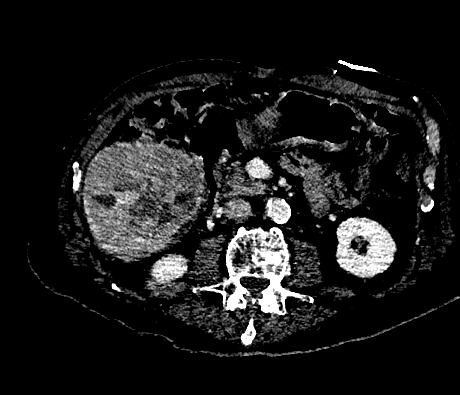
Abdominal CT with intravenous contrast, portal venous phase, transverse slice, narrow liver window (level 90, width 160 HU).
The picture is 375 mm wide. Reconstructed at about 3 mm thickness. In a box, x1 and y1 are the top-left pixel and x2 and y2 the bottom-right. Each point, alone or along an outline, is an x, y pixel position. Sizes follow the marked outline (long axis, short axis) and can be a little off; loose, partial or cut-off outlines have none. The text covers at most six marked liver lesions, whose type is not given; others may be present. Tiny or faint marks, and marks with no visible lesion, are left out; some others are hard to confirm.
Rounded lesion mostly in the right hepatic lobe, subcapsular, about 10.2 x 9.3 cm. It enhances only in part, measuring from about 35 to 105 HU. Its outline runs through 118,142 135,142 142,145 159,143 179,145 195,157 204,180 202,203 188,225 161,246 136,254 117,251 98,236 92,224 91,205 86,194 86,177 95,158 103,149.